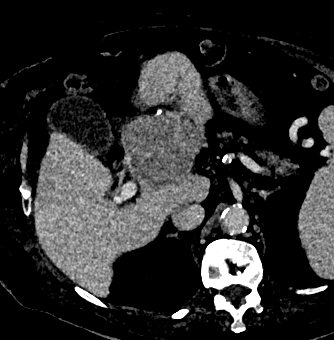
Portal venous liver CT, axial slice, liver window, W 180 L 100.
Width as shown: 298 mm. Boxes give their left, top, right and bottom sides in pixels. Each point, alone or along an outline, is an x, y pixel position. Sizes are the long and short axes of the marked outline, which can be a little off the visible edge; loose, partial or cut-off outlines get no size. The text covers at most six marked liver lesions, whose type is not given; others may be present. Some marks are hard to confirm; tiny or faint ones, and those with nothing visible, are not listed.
Findings: This slice shows a hypoattenuating lesion in the liver, about 7.6 x 6.9 cm. It measures about 80 HU against about 100 HU in the liver around it. Its edge follows (163, 113) (176, 113) (188, 118) (200, 129) (204, 142) (194, 156) (190, 173) (186, 179) (178, 184) (169, 184) (158, 189) (154, 189) (136, 175) (126, 161) (125, 149) (121, 141) (121, 130) (124, 125) (133, 120).
Impression: Hypoattenuating lesion, 7.6 cm, in the liver.